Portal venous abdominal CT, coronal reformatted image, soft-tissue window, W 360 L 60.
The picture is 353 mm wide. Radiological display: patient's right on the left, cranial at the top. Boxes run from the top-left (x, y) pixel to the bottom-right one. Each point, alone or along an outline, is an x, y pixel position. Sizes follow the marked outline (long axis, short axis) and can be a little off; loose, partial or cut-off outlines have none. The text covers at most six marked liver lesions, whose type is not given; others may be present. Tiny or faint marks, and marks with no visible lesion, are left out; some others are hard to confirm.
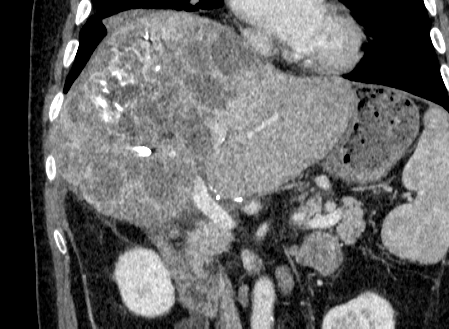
- Findings: Large heterogeneous lesion mainly in the right lobe, subcapsular.
- Appearance: It is heterogeneous, ranging from about 35 to 135 HU. It contains markedly hyperattenuating material (over 1000 HU) at (144, 151).
- Position: It lies at (127, 114).
- Impression: Large heterogeneous lesion mainly in the right lobe on this plane.